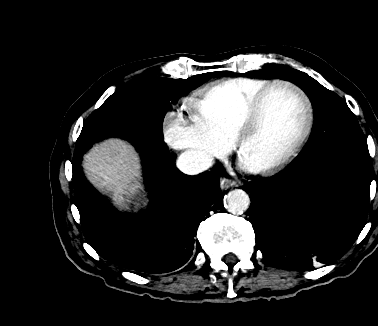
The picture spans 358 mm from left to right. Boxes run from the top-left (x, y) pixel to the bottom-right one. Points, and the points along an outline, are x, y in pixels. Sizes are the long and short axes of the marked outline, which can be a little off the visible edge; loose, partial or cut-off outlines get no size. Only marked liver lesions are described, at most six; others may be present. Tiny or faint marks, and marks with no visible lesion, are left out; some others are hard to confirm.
Abdominal CT with intravenous contrast, portal venous phase, axial image, narrow liver window (level 80, width 150 HU).
There is a hypoattenuating, poorly enhancing lesion in the right lobe. This slice passes near its upper end. It measures about 50 HU against about 100 HU in the liver around it. Location on the image: (133, 202).